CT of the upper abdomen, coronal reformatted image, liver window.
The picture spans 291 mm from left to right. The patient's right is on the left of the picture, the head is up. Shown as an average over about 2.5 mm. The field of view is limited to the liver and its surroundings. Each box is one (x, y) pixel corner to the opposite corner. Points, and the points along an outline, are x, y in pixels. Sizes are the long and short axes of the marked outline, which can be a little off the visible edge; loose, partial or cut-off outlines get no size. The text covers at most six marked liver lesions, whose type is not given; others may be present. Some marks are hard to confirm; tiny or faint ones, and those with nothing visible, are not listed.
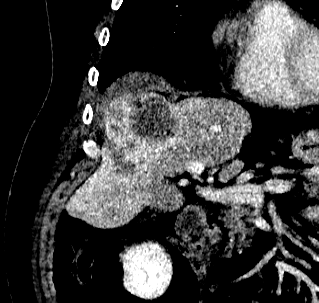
{"findings": "This plane shows at least two marked areas that join into one lesion outside it. (1a) 49 x 41 mm hypoattenuating part mostly in the right hepatic lobe, within (129, 91) to (175, 140). (1b) Lobulated hypoattenuating part in the right lobe, at (124, 166).", "appearance": "Part 1a is hypoattenuating to the liver parenchyma by about 55 HU (25 versus 80 HU)."}